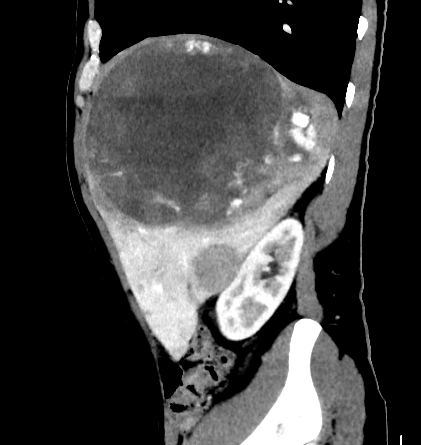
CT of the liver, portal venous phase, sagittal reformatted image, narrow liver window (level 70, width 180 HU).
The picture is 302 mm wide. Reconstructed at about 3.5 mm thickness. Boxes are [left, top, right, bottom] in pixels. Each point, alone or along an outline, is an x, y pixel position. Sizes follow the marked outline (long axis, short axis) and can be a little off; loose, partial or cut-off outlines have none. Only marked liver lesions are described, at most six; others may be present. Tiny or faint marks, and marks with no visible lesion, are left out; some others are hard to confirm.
Findings: Two marked liver lesions are seen on this plane. (1) Large hypoattenuating mass mainly in the right lobe, subcapsular, at (181, 132). (2) Round lesion, 3.8 x 3.3 cm, in the right hepatic lobe, outline 214,243 230,245 237,252 240,258 240,266 236,277 228,287 219,291 207,292 197,286 192,267 192,261 202,249. Lesion 1 is hypoattenuating to the liver parenchyma by about 55 HU (45 versus 100 HU). It enhances only in part, measuring from about 25 to 90 HU.
Conclusion: Two liver lesions in the right lobe on this plane.